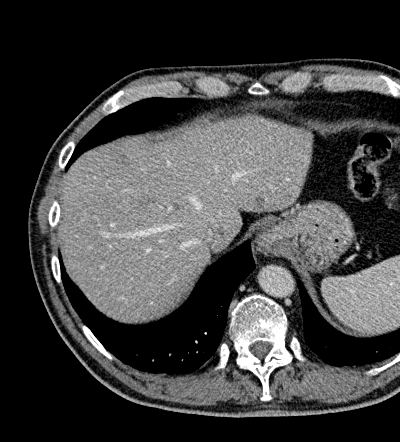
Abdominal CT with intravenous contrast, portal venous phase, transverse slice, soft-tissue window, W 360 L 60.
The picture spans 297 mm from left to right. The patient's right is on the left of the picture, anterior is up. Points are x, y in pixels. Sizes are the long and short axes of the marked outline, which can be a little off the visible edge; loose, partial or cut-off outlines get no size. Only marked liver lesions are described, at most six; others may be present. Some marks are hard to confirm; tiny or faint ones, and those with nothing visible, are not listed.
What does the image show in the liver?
This slice shows two marked liver lesions. (1) 0.8 x 0.6 cm hypoattenuating lesion in the left lobe, at (259, 201). (2) Hypoattenuating lesion, in the right hepatic lobe, at (142, 203). It is larger on the slices below. Lesion 1 is too small to characterize.